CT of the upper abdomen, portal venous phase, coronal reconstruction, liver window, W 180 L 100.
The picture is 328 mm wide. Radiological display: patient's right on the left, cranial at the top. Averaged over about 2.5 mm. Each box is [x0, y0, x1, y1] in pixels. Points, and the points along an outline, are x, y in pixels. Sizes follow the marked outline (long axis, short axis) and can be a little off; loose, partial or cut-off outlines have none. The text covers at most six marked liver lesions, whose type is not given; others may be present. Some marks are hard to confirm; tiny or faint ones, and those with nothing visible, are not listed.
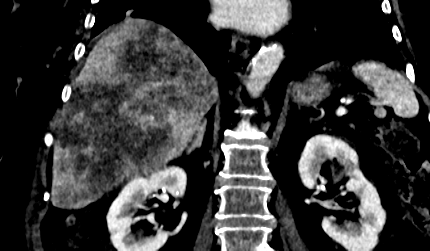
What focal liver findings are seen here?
This plane shows a large lobulated hypoattenuating lesion in the right hepatic lobe, abutting the liver capsule.
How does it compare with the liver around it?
It is hypoattenuating to the liver parenchyma by about 50 HU (55 versus 105 HU). It is partially enhancing, ranging from about 30 to 90 HU. It may consist of adjoining lesions.
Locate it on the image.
Location on the image: (109, 128).